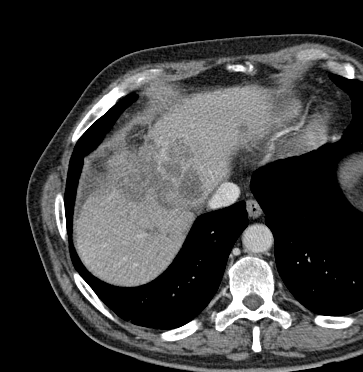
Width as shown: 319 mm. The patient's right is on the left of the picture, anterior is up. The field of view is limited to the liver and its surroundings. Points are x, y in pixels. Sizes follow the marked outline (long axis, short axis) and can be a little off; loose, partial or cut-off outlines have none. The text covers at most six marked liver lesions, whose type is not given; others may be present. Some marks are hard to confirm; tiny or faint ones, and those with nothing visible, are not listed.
Portal venous CT of the liver, transverse slice, soft-tissue window.
FINDINGS: Two marked liver lesions are seen on this slice. (1) Large lobulated hypoattenuating mass mainly in the right lobe, at (133, 173). (2) Hypoattenuating, poorly enhancing lesion, in the right hepatic lobe, at (155, 231). Lesion 1's attenuation is about 50 HU; the adjacent liver is about 85 HU. It is partially enhancing, ranging from about 5 to 80 HU. It may consist of adjoining lesions.
Summary: Two liver lesions in the right lobe on this slice.